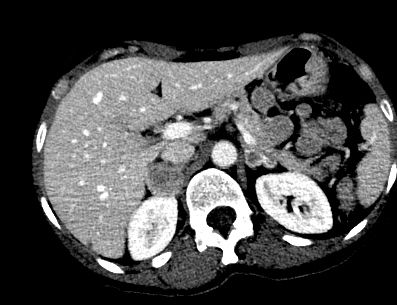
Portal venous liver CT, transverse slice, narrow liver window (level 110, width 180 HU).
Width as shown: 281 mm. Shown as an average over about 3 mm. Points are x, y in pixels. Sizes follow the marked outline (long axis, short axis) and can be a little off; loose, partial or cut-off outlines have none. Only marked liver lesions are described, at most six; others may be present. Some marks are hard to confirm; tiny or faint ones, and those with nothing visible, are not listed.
Hypoattenuating lesion in the right liver lobe, toward the back, about 4 mm. At this size it is too small to characterize. It lies at (90, 247).